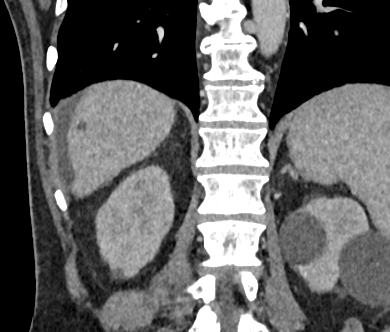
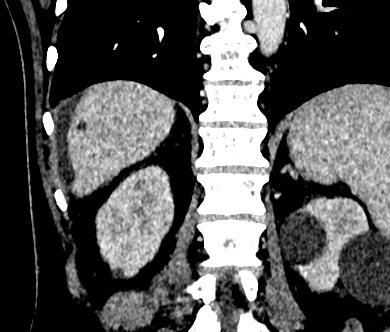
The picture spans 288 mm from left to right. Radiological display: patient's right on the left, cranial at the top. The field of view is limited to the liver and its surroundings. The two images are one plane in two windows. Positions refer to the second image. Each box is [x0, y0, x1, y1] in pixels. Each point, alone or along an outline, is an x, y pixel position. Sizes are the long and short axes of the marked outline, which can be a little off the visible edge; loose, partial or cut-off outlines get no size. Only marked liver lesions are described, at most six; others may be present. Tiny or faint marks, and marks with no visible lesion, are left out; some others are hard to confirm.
CT abdomen, coronal reformat, shown in an abdominal window and a narrow liver window.
FINDINGS: There is a hypoattenuating lesion in the right lobe, measuring about 8 mm. At this size it is too small to characterize. Location on the image: [76, 122, 86, 130].
Conclusion: Hypoattenuating lesion in the right lobe, 8 mm on this plane.